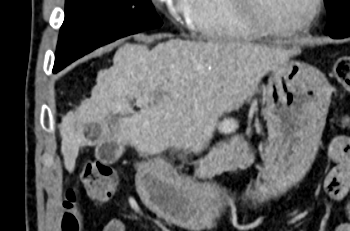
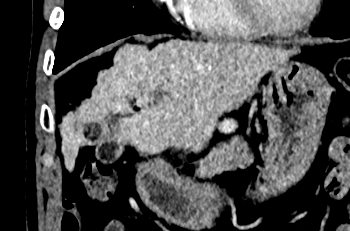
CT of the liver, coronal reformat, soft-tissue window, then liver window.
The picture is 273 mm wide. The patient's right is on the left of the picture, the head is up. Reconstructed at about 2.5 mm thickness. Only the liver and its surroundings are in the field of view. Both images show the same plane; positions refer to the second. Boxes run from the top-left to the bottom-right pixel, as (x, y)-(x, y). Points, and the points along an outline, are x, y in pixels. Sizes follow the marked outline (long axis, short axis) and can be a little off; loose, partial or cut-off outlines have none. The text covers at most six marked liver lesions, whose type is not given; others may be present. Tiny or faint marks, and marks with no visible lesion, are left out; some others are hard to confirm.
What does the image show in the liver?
A round hypoattenuating lesion is seen in the right liver lobe; it measures about 16 by 15 mm on this plane.
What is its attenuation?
Its attenuation is about 35 HU; the adjacent liver is about 100 HU. It is well defined.
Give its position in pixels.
Its outline runs through (88, 122) (98, 123) (101, 127) (102, 131) (98, 139) (90, 140) (84, 136) (83, 126) (85, 123).